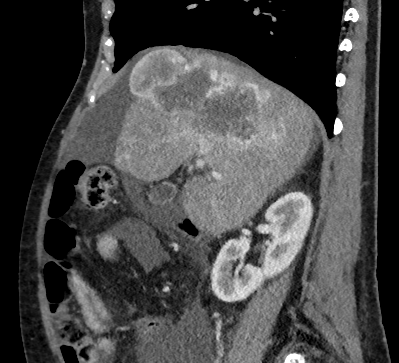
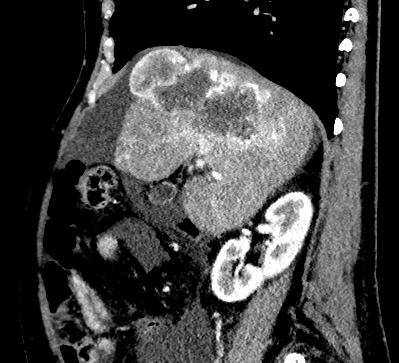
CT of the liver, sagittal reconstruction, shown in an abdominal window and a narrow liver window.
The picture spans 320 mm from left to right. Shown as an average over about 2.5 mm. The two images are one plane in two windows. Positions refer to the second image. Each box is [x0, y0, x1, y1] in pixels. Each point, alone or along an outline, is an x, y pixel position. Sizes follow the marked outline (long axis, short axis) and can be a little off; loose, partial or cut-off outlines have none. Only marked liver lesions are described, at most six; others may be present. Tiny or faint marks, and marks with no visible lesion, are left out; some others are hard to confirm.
{"findings": "There is a large lobulated heterogeneous lesion in the liver.", "appearance": "Its attenuation is heterogeneous, from about 20 to 115 HU. It may consist of adjoining lesions.", "position": "It lies at (230, 113).", "impression": "Large lobulated heterogeneous lesion in the liver on this plane."}